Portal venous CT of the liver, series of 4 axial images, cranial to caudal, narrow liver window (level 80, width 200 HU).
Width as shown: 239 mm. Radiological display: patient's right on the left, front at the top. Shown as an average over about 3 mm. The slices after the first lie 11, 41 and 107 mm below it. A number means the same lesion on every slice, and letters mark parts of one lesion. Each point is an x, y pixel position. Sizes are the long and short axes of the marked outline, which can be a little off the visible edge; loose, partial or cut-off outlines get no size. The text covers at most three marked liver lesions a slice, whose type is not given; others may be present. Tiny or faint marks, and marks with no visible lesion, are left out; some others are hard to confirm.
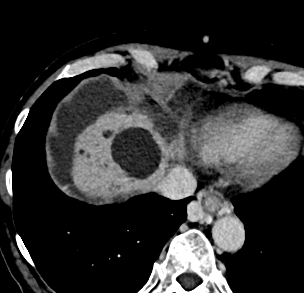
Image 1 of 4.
Three marked liver lesions are seen on this slice. (1) 4.1 x 3.5 cm hypoattenuating focal lesion in the liver, at (135, 150). (2) Hypoattenuating focal lesion, 0.7 cm, in the liver, at (106, 134). (3) Hypoattenuating lesion, 0.4 cm, in the right liver lobe, at (81, 151). Lesions 2 and 3 are too small to characterize. Lesion 1's attenuation is about 10 HU; the adjacent liver is about 95 HU. It is well circumscribed.
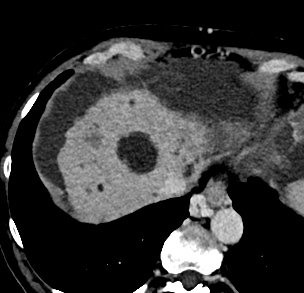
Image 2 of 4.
This slice shows at least four marked liver lesions. (1) Hypoattenuating lesion, 3.4 x 2.7 cm, in the liver, at (136, 150). (4) Hypoattenuating lesion, in the right lobe, at (93, 137). (5) 0.6 cm hypoattenuating lesion in the right lobe, at (100, 187). At this size, lesion 5 is too small to characterize. Lesion 1 measures about 10 HU against about 95 HU in the liver around it. It is well defined.
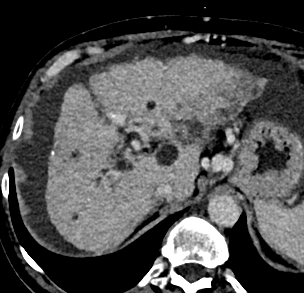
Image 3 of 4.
At least four marked liver lesions are seen on this slice. (6) Large hypoattenuating lesion, mostly in the left hepatic lobe, at (193, 129). (7) 0.8 cm hypoattenuating focal lesion in the liver, at (150, 105). (8) Hypoattenuating lesion in the left liver lobe, at (254, 90). At this size, lesion 7 is too small to characterize. Lesion 6 is hypoattenuating to the liver parenchyma by about 45 HU (45 versus 90 HU). It is partially enhancing, ranging from about 5 to 75 HU.
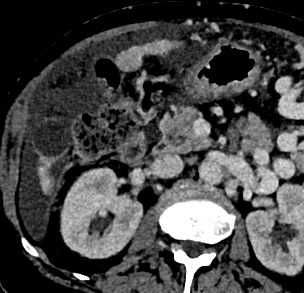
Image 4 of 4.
(9) Round focal lesion in the right lobe, about 2.8 x 2.7 cm. Position: (51, 139).
IMPRESSION: The scan holds more than 15 marked liver lesions in both lobes.